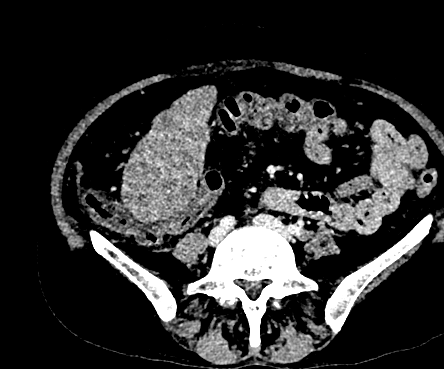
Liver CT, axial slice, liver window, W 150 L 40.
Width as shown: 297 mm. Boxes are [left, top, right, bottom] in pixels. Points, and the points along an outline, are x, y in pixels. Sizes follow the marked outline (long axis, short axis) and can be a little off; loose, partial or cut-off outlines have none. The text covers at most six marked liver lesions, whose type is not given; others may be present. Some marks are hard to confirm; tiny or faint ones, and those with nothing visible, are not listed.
- Findings: A hypoattenuating lesion is seen in the liver, subcapsular; it measures about 13 by 12 mm on this slice.
- Appearance: Its attenuation is about 35 HU; the adjacent liver is about 55 HU.
- Position: It lies within [155, 113, 172, 130].
- Impression: Hypoattenuating lesion, 1.3 cm, in the liver.